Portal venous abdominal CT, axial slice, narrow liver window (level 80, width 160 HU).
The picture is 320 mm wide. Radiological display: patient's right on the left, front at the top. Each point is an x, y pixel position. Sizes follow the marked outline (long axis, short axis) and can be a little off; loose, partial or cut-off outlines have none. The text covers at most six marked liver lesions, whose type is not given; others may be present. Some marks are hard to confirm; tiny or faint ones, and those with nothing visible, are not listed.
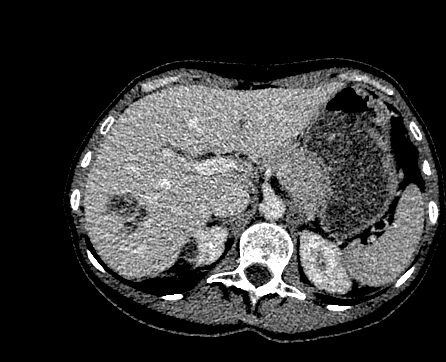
{"findings": "This slice shows a rounded hypoattenuating, poorly enhancing lesion in the right liver lobe, about 30 x 26 mm.", "appearance": "Its attenuation is about 55 HU; the adjacent liver is about 100 HU.", "impression": "Rounded hypoattenuating, poorly enhancing lesion in the right liver lobe, up to 3.0 cm here."}